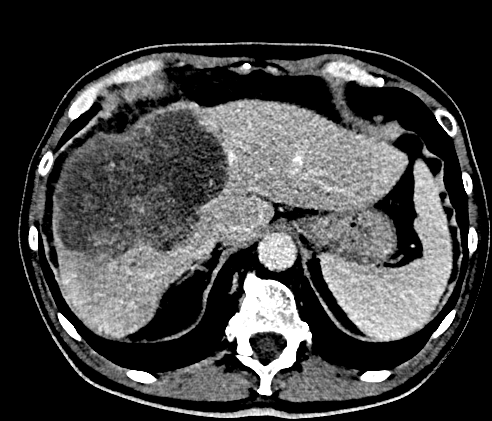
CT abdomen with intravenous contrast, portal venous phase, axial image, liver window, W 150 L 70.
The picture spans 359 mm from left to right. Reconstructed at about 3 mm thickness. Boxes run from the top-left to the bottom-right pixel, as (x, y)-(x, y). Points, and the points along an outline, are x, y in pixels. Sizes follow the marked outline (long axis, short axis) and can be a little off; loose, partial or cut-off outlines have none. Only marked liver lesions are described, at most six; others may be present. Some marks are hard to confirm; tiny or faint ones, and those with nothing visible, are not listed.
This slice shows a poorly enhancing, hypoattenuating lesion mostly in the right hepatic lobe, about 13.7 x 9.8 cm. Its attenuation is about 35 HU; the adjacent liver is about 85 HU. Its edge follows (178, 109) (198, 115) (200, 124) (217, 138) (227, 164) (222, 189) (198, 208) (191, 235) (169, 250) (142, 244) (117, 256) (66, 248) (56, 231) (55, 197) (77, 157) (104, 142) (125, 143) (150, 116).